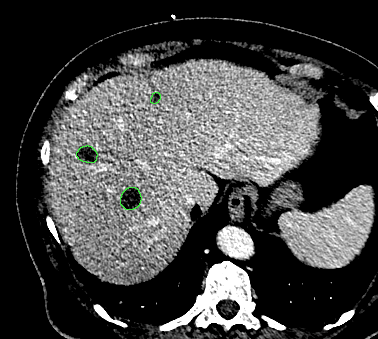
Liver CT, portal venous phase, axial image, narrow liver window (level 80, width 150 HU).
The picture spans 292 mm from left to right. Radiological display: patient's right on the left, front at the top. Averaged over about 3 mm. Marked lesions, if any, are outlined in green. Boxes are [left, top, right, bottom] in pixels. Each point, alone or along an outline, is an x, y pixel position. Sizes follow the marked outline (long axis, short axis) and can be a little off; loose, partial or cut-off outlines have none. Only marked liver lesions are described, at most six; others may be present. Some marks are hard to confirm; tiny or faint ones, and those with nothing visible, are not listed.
Three marked liver lesions are seen on this slice. (1) Round hypoattenuating focal lesion, 1.7 x 1.5 cm, in the right liver lobe, at (131, 198). (2) 1.5 x 1.2 cm hypoattenuating focal lesion in the right hepatic lobe, at (87, 153). (3) Hypoattenuating lesion, 0.8 x 0.6 cm, in the liver, at (156, 96). Lesion 3 is too small to characterize. Lesion 1 measures about 5 HU against about 85 HU in the liver around it. Its margin is well defined.